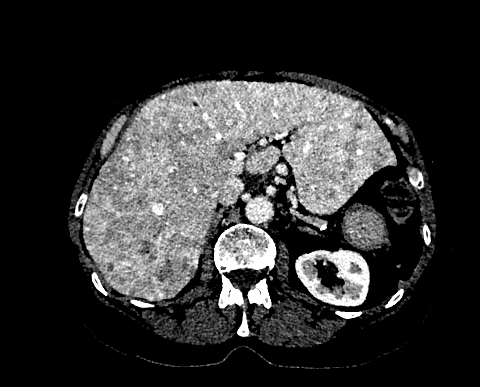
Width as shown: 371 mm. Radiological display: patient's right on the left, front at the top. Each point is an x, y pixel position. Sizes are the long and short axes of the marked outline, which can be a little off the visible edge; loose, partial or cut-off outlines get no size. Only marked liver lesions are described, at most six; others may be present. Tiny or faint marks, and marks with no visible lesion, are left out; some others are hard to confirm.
Abdominal CT with intravenous contrast, portal venous phase, transverse slice, narrow liver window (level 100, width 160 HU).
This slice shows at least four marked areas, which belong to at least three liver lesions. (1a) Hypoattenuating part in the right lobe, posteriorly, at (175, 270). (2) Lobulated hypoattenuating mass lesion in the left liver lobe, at (351, 148). It is larger on the slices above. (1b) Ovoid hypoattenuating part, 17 by 12 mm, in the right hepatic lobe, toward the back, at (147, 251). (3) Hypoattenuating focal lesion, 4 mm, in the right liver lobe, toward the back, at (110, 267). At this size, lesion 3 is too small to characterize. Part 1a's attenuation is about 100 HU; the adjacent liver is about 120 HU. It may consist of adjoining lesions.